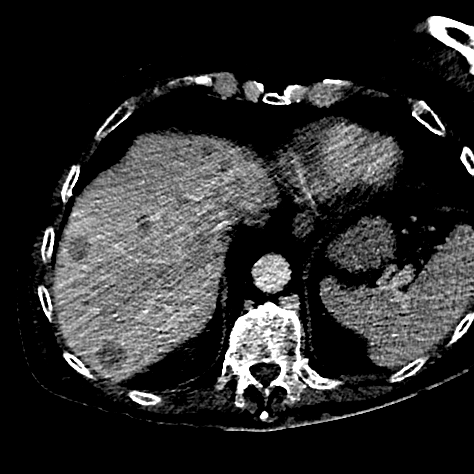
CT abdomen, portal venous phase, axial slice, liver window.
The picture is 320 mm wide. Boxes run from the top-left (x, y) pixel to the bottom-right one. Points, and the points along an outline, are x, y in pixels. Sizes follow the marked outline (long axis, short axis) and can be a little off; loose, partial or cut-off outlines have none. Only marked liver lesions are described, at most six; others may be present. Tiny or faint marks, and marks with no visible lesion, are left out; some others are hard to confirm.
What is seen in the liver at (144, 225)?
Hypoattenuating focal lesion in the right lobe. It is larger on the slices below.
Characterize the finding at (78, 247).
Round hypoattenuating lesion in the right liver lobe. It is larger on the slices below. It is hypoattenuating to the liver parenchyma by about 30 HU (95 versus 125 HU).
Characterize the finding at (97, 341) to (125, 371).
Round hypoattenuating lesion in the right liver lobe, posteriorly, about 2.1 x 2.0 cm. It measures about 85 HU against about 115 HU in the liver around it.